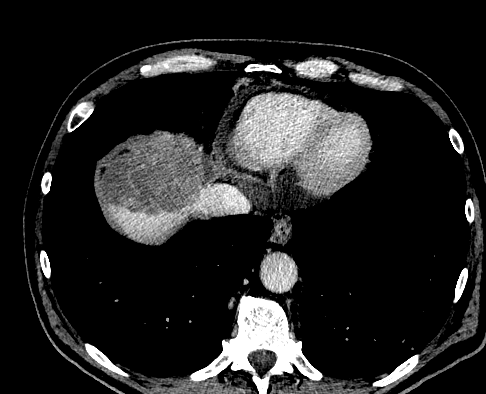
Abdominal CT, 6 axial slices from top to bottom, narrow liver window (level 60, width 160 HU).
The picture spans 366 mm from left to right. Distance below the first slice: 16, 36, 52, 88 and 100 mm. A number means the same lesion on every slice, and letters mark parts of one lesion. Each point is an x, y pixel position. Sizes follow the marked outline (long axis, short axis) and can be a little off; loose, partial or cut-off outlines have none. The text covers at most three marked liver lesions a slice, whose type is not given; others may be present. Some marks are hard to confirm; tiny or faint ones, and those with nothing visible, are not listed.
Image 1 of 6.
(1) There is a large hypoattenuating lesion in the liver. It measures about 50 HU against about 75 HU in the liver around it. It lies at (166, 181).
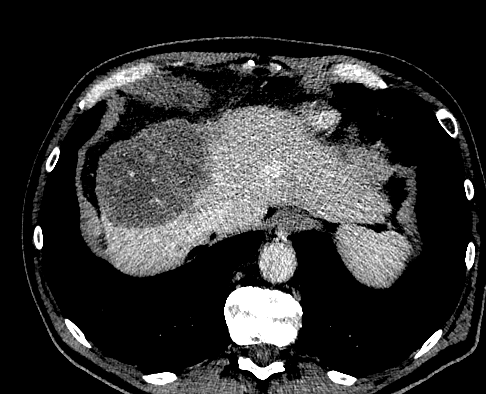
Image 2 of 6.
(1) There is an ovoid hypoattenuating mass lesion mainly in the right lobe, subcapsular, measuring about 9.6 x 7.1 cm. It measures about 40 HU against about 85 HU in the liver around it.
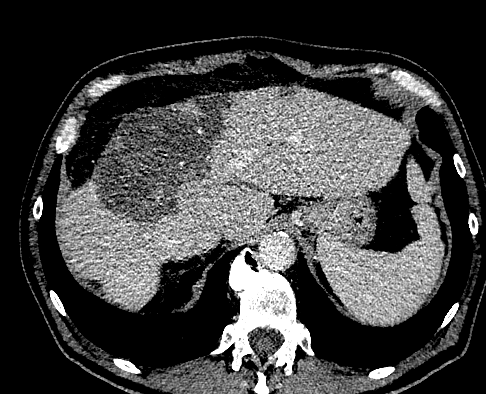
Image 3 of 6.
This slice shows two marked liver lesions. (1) 12.6 x 7.5 cm hypoattenuating lesion in the liver, subcapsular, at (154, 152). (2) Hypoattenuating lesion, 1.3 x 0.9 cm, in the left lobe, abutting the liver capsule, at (284, 92). Lesion 1 is hypoattenuating to the liver parenchyma by about 40 HU (35 versus 75 HU).
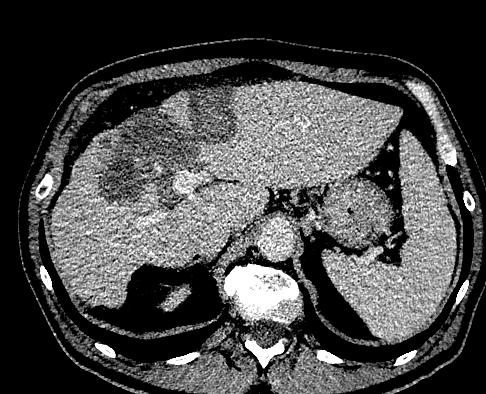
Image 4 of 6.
(1) There is a lobulated hypoattenuating mass lesion in the liver, measuring about 12.4 x 5.4 cm overall. It is hypoattenuating to the liver parenchyma by about 40 HU (40 versus 80 HU). It may consist of adjoining lesions.
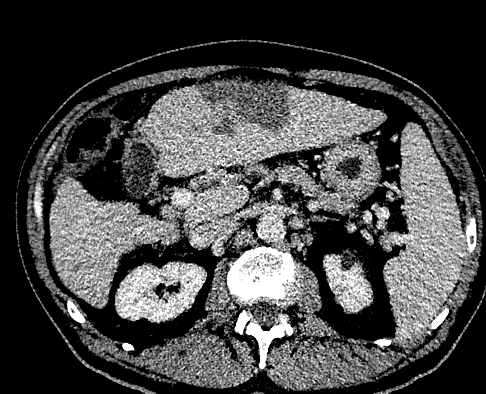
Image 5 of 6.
(1) A lobulated hypoattenuating lesion is seen in the left lobe, abutting the liver capsule; it measures about 6.8 x 4.6 cm overall on this slice. It is hypoattenuating to the liver parenchyma by about 40 HU (40 versus 80 HU). Its outline is notched, as when neighboring lesions touch.
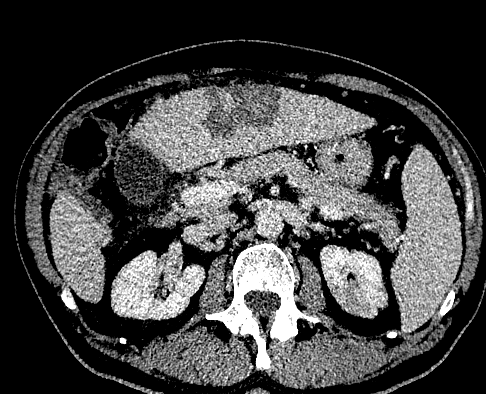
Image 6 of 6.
(1) This slice shows a large hypoattenuating lesion in the left hepatic lobe, abutting the liver capsule. It is larger on the slices above. It measures about 45 HU against about 85 HU in the liver around it. Position: (255, 103).
IMPRESSION: Two marked liver lesions are seen on these slices in both lobes.